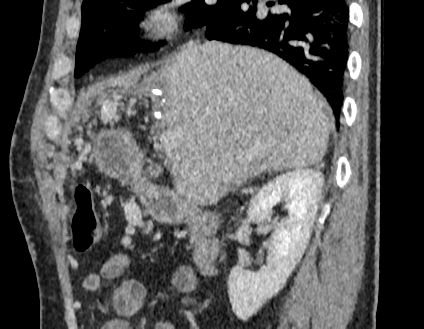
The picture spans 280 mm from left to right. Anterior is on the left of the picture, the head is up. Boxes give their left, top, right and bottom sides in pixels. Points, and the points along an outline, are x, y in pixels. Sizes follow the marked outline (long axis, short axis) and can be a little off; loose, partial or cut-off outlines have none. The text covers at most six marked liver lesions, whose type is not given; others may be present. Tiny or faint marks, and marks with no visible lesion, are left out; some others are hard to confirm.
Portal venous abdominal CT, sagittal reconstruction, abdominal window (level 40, width 400 HU).
On this image: No liver lesion is outlined on this plane. Liver attenuation is about 95 HU.